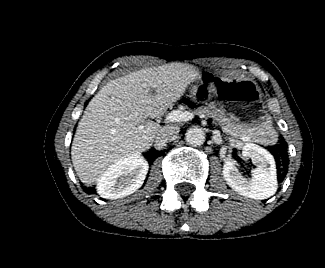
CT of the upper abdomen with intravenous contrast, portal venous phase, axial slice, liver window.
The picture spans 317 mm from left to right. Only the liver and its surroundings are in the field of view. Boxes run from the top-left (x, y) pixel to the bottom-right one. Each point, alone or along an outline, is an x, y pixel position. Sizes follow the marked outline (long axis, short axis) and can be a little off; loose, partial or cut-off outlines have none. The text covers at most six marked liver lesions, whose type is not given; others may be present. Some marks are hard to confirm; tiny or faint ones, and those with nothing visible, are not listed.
On this image: Hypoattenuating lesion in the liver, about 8 mm. Its bounding box is (149, 88) to (155, 94).
Conclusion: Hypoattenuating lesion, 8 mm, in the liver.